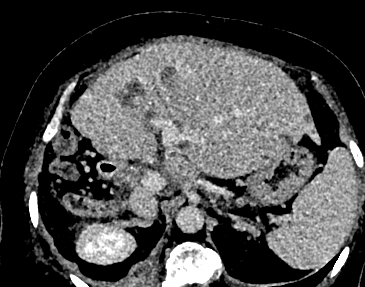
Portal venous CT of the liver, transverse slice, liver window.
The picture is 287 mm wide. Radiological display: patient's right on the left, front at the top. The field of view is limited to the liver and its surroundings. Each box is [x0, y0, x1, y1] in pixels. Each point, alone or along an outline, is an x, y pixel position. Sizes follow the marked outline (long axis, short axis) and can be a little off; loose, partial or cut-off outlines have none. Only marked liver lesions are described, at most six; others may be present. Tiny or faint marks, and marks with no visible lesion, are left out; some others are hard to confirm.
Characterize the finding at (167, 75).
Oval hypoattenuating lesion in the liver. It is larger on the slices above. Its attenuation is about 55 HU; the adjacent liver is about 85 HU.
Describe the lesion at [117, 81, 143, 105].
Poorly enhancing, hypoattenuating lesion in the liver, about 22 x 15 mm. It measures about 45 HU against about 85 HU in the liver around it.